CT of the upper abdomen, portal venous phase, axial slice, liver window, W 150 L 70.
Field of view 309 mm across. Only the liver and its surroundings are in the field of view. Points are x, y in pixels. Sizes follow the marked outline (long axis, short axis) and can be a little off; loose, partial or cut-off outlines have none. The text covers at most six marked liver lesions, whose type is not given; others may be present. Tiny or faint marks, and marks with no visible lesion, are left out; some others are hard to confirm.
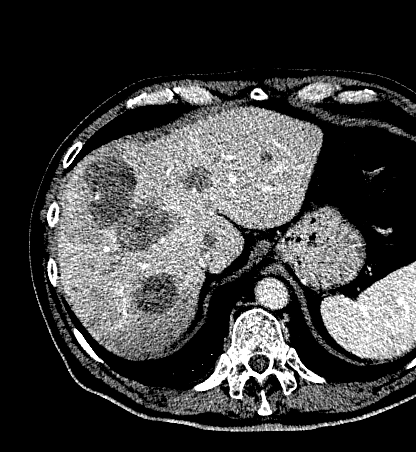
Findings: There are five marked areas on this slice; they are parts of four liver lesions. (1a) Lobulated hypoattenuating, poorly enhancing part mostly in the right hepatic lobe, 8.3 x 4.9 cm overall, at (111, 181). (1b) 3.6 x 3.0 cm poorly enhancing, hypoattenuating part in the right hepatic lobe, toward the back, at (156, 294). (2) 2.2 x 1.8 cm hypoattenuating, poorly enhancing focal lesion in the liver, at (198, 178). (3) 1.1 x 1.0 cm round poorly enhancing, hypoattenuating lesion in the liver, at (210, 240). (4) 0.9 x 0.7 cm hypoattenuating lesion in the left hepatic lobe, at (266, 157). At this size, lesion 4 is too small to characterize. Part 1a measures about 55 HU against about 95 HU in the liver around it. Its outline is notched, as when neighboring lesions touch.
IMPRESSION: Multiple liver lesions in both lobes, up to 8.3 cm here. All are hypoattenuating to the liver.